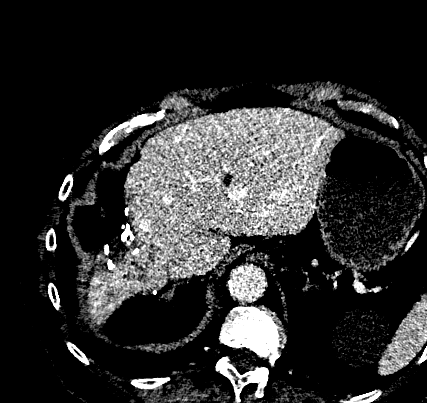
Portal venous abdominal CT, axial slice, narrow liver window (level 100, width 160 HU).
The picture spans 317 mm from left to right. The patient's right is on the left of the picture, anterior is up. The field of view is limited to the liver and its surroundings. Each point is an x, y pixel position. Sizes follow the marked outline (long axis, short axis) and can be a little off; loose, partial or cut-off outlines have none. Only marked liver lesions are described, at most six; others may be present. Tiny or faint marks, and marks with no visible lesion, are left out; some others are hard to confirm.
On this image: Two focal liver lesions are marked on this slice. (1) Slightly hypoattenuating lesion in the liver, at (138, 264). (2) Hypoattenuating focal lesion, 7 mm, in the liver, at (227, 178). Lesion 2 is too small to characterize. Lesion 1's attenuation is about 100 HU; the adjacent liver is about 115 HU.
Summary: Two liver lesions on this slice.